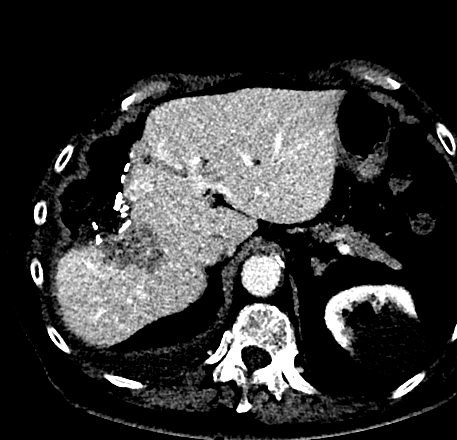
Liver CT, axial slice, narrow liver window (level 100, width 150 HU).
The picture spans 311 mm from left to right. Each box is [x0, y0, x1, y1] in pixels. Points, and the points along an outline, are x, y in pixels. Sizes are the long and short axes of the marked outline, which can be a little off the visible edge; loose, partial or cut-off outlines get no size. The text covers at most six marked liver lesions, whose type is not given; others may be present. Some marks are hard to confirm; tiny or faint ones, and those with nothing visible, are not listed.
This slice shows three marked liver lesions. (1) 44 by 31 mm hypoattenuating lesion in the right lobe, outline 138,224 147,224 157,235 163,251 163,258 159,266 153,271 149,272 134,266 120,268 113,263 106,262 101,249 103,241 107,237 115,237 126,228. (2) Hypoattenuating lesion, 6 mm, in the liver, within [143, 156, 150, 162]. (3) 4 mm hypoattenuating lesion in the left liver lobe, outline 255,160 258,160 259,163 256,164 254,162. Lesions 2 and 3 are too small to characterize. Lesion 1 is hypoattenuating to the liver parenchyma by about 40 HU (85 versus 125 HU).